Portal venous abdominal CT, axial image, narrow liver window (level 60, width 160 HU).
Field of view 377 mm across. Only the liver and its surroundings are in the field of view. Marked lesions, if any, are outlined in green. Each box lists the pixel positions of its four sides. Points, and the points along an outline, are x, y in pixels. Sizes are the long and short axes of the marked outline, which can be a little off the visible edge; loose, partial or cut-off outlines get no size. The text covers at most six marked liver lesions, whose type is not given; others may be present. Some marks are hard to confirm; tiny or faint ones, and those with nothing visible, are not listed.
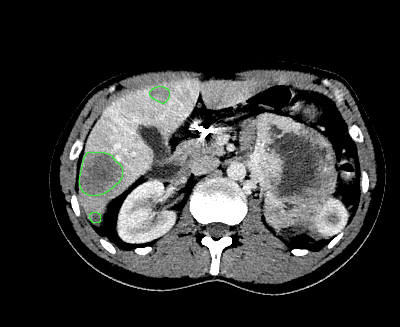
Description: This slice shows three marked liver lesions. (1) 4.2 x 3.9 cm rounded hypoattenuating lesion in the right hepatic lobe, subcapsular, at (100, 172). (2) 1.8 x 1.4 cm oval hypoattenuating lesion in the liver, at (161, 94). (3) Hypoattenuating focal lesion, 1.0 x 0.9 cm, in the right liver lobe, at (95, 217). Lesion 1 measures about 55 HU against about 80 HU in the liver around it.
IMPRESSION: Multiple liver lesions, up to 4.2 cm here. All are hypoattenuating to the liver.